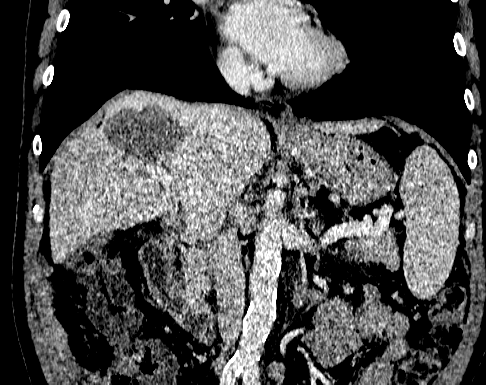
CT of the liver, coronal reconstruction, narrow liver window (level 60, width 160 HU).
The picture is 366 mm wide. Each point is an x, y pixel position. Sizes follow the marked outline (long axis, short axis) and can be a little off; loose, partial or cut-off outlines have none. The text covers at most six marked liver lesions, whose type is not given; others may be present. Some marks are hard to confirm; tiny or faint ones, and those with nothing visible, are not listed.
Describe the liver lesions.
There is an oval hypoattenuating mass in the right hepatic lobe, measuring about 62 x 44 mm.
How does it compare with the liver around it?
Its attenuation is about 40 HU; the adjacent liver is about 85 HU.